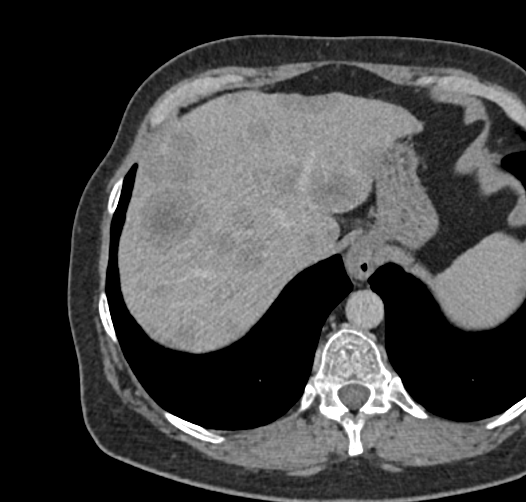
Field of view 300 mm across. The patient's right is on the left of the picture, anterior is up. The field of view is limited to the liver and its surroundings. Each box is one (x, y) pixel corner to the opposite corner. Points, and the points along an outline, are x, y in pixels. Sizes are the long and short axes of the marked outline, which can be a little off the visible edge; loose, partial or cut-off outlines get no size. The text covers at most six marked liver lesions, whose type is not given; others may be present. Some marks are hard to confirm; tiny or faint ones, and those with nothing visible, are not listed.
Portal venous liver CT, axial image, soft-tissue window, W 400 L 40.
There are nine marked areas on this slice; they are parts of seven liver lesions. (1a) Lobulated hypoattenuating part, 70 x 37 mm overall, in the right liver lobe, within (138, 131) to (204, 250). (2a) Hypoattenuating part, 36 x 28 mm overall, in the liver, outline 241,208 249,211 255,220 253,227 247,233 258,238 263,244 263,262 258,268 252,270 239,268 235,264 232,256 216,252 210,241 214,235 219,233 230,233 237,237 246,233 237,229 234,225 234,213. (3) 29 x 22 mm oval poorly enhancing, hypoattenuating focal lesion in the left lobe, within (308, 170) to (358, 207). (2b) Hypoattenuating part in the liver, at (284, 180). (4) Hypoattenuating mass, in the left lobe, abutting the liver capsule, at (297, 105). This slice passes near its upper end. (1b) 17 x 14 mm hypoattenuating part in the liver, within (247, 120) to (275, 143). Part 1a is hypoattenuating to the liver parenchyma by about 25 HU (55 versus 80 HU). It may consist of adjoining lesions.